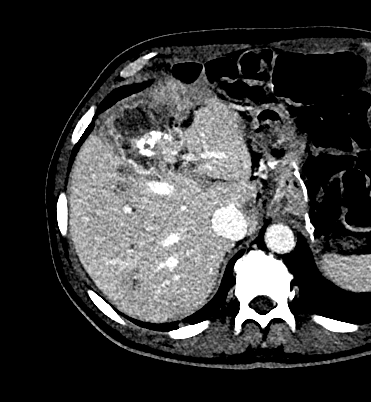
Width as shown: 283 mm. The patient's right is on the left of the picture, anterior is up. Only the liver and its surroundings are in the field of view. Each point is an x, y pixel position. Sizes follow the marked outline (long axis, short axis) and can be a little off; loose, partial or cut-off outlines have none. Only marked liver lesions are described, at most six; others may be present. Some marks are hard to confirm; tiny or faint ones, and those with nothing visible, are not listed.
Portal venous liver CT, axial image, liver window.
{"findings": "This slice shows four marked areas, which belong to three liver lesions. (1a) Large lobulated heterogeneous part, mainly in the right lobe, at (139, 132). (1b) Hypoattenuating part, 6 mm, in the right liver lobe, at (121, 187). (2) Hypoattenuating lesion, 6 mm, in the liver, at (249, 205). (3) Hypoattenuating lesion, in the right hepatic lobe, toward the back, at (134, 282). It is larger on the slices above.", "appearance": "Part 1a's outline is notched, as when neighboring lesions touch.", "impression": "Multiple liver lesions."}